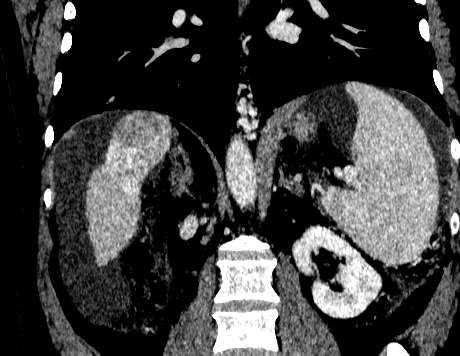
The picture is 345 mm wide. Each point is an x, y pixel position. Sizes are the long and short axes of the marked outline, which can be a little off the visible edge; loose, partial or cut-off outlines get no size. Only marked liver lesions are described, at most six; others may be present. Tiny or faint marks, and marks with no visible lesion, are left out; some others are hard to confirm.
Portal venous abdominal CT, coronal reformat, narrow liver window (level 80, width 200 HU).
- Findings: A lesion with heterogeneous contrast enhancement is seen in the right hepatic lobe.
- Appearance: It ranges from about 60 to 140 HU.
- Position: (136, 140).
- Impression: Lesion with heterogeneous contrast enhancement in the right hepatic lobe on this plane.